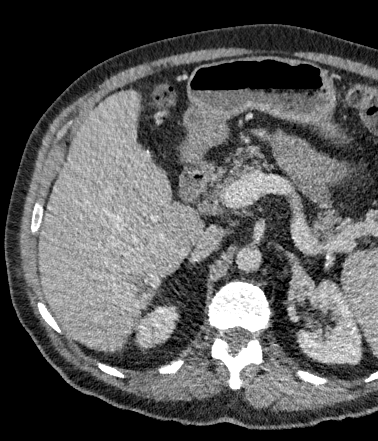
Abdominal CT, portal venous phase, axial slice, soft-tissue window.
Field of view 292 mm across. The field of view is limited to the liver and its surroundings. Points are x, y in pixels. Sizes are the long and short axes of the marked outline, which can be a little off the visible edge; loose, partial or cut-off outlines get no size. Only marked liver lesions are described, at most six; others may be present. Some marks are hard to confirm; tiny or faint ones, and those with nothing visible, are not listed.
Description: A poorly enhancing, hypoattenuating focal lesion is seen in the right liver lobe, toward the back. It is hypoattenuating to the liver parenchyma by about 55 HU (50 versus 105 HU). Location on the image: (140, 283).
Impression: Poorly enhancing, hypoattenuating focal lesion in the right liver lobe on this slice.